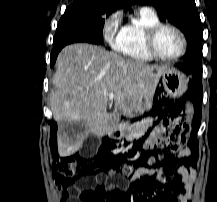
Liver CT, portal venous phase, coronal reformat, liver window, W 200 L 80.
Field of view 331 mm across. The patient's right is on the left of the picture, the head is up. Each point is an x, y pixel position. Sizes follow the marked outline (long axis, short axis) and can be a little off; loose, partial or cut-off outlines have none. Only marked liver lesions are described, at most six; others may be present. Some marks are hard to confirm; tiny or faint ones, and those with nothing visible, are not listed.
Description: This plane shows seven marked areas, which belong to four liver lesions. (1a) 49 x 39 mm poorly enhancing, hypoattenuating part in the right hepatic lobe, at (71, 132). (1b) Slightly hypoattenuating part, in the liver, at (118, 111). (1c) Faintly hypoattenuating part, 16 x 13 mm, in the left liver lobe, at (127, 101). (2) Hypoattenuating lesion in the right lobe, at (67, 97). This plane passes near its edge. (1d) Rounded hypoattenuating part, 11 x 10 mm, in the liver, at (134, 112). (3) Hypoattenuating lesion, 9 x 7 mm, in the left liver lobe, at (154, 71). Lesion 3 is too small to characterize. Part 1a is hypoattenuating to the liver parenchyma by about 30 HU (60 versus 90 HU).
Impression: Multiple liver lesions in both lobes, up to 4.9 cm here. All are hypoattenuating to the liver.